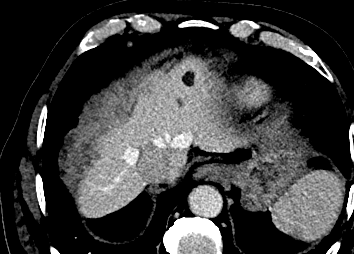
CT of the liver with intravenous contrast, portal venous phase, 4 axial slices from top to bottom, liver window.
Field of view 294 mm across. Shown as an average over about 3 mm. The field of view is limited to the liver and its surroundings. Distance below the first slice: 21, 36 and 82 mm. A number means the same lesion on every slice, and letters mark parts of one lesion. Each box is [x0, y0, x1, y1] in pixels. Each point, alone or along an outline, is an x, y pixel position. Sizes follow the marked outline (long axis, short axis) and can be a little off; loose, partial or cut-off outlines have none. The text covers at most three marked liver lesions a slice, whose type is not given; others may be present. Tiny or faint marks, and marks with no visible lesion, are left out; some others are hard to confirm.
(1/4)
(1) Rounded hypoattenuating focal lesion in the left lobe, about 12 by 11 mm. It is hypoattenuating to the liver parenchyma by about 100 HU (0 versus 100 HU). It is well circumscribed. Location on the image: [182, 72, 194, 85].
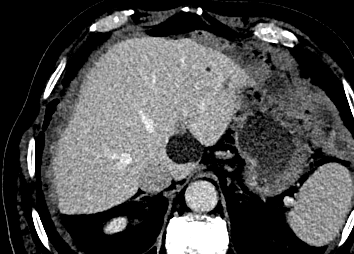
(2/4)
At least two marked liver lesions are seen on this slice. (2) Round hypoattenuating lesion, 29 by 27 mm, in the liver, within [167, 132, 200, 163]. (3) 3 mm hypoattenuating lesion in the left liver lobe, within [206, 68, 209, 70]. At this size, lesion 3 is too small to characterize. Lesion 2's attenuation is about 15 HU; the adjacent liver is about 100 HU. Its margin is well defined.
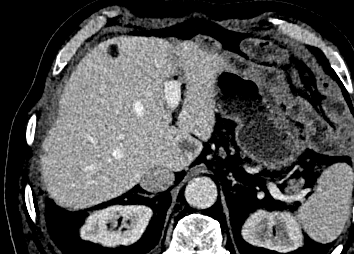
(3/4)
Two focal liver lesions are marked on this slice. (4) Hypoattenuating focal lesion, 11 by 9 mm, in the liver, within [107, 45, 118, 57]. (2) Hypoattenuating lesion, in the liver, at (185, 145). This slice passes near its lower end. Lesion 4 measures about 0 HU against about 105 HU in the liver around it. Its margin is well defined.
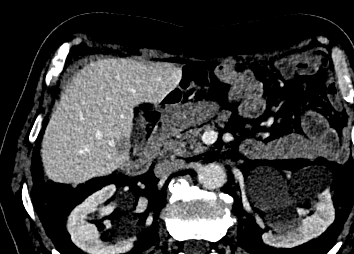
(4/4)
(5) A round hypoattenuating lesion is seen in the right lobe; it measures about 14 by 12 mm on this slice. It is hypoattenuating to the liver parenchyma by about 30 HU (70 versus 100 HU). It lies within [115, 137, 128, 153].
Conclusion: Five marked liver lesions are seen on these slices in both lobes.